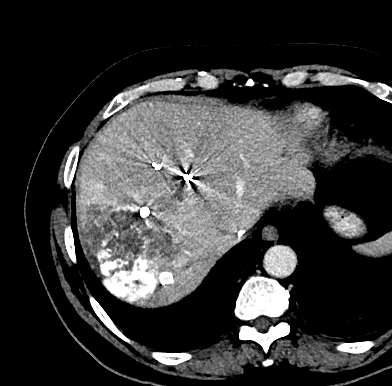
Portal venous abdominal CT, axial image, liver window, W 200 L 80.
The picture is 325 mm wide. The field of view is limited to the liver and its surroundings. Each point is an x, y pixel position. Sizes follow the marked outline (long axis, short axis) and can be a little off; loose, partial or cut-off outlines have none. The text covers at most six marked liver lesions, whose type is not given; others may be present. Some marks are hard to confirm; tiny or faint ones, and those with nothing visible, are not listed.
On this image: Two marked liver lesions are seen on this slice. (1) Large heterogeneous mass lesion in the right lobe, at (140, 263). (2) Hypoattenuating, poorly enhancing focal lesion in the liver, at (176, 190).
Summary: Two liver lesions on this slice.